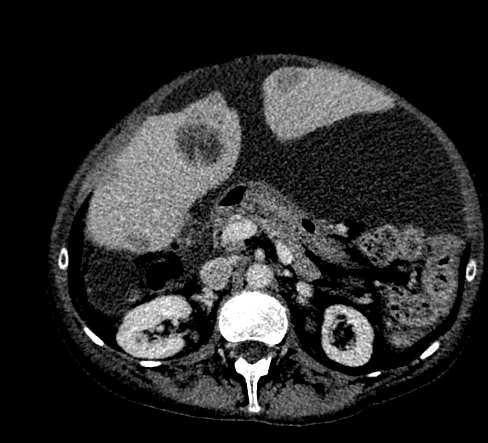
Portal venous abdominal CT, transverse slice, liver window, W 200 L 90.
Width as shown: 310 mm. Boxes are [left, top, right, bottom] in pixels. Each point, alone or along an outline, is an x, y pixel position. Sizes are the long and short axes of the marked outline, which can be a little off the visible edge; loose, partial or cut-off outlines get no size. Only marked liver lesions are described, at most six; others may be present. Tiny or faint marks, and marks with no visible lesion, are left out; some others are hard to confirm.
This slice shows four marked liver lesions. (1) Poorly enhancing, hypoattenuating mass lesion mainly in the left lobe, at (198, 142). It is larger on the slices above. (2) 19 x 16 mm hypoattenuating lesion in the left liver lobe, within [271, 69, 300, 93]. (3) Ovoid hypoattenuating focal lesion, 13 x 7 mm, in the right liver lobe, within [129, 237, 148, 249]. (4) Mildly hypoattenuating lesion, in the right hepatic lobe, at (109, 172). Lesion 1 measures about 50 HU against about 105 HU in the liver around it.